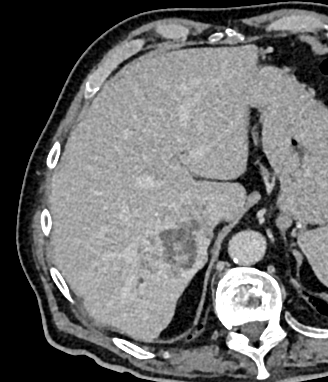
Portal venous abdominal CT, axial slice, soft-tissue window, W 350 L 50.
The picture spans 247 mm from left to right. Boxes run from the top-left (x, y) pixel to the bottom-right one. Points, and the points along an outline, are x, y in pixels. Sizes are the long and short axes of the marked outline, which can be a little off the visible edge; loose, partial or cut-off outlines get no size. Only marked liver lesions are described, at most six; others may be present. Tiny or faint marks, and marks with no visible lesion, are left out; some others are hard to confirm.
- Findings: This slice shows a lobulated hypoattenuating mass mostly in the right hepatic lobe.
- Appearance: Its attenuation is about 60 HU; the adjacent liver is about 110 HU. It is partially enhancing, ranging from about 20 to 110 HU. Its outline is notched, as when neighboring lesions touch.
- Position: (176, 247).
- Impression: Lobulated hypoattenuating mass mostly in the right hepatic lobe on this slice.